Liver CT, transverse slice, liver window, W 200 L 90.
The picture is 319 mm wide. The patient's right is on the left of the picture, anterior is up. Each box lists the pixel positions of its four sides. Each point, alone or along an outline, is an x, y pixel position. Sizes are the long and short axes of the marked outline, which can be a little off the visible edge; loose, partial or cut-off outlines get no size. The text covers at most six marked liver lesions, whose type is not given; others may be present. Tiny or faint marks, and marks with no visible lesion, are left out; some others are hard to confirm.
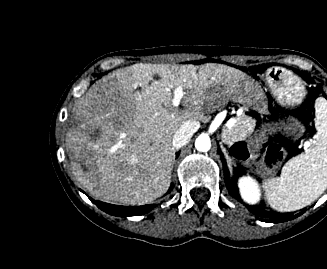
On this image: This slice shows at least six marked areas, which belong to at least four liver lesions. (1a) Slightly hypoattenuating part in the right hepatic lobe, at (111, 105). (2) Hypoattenuating lesion in the liver, at (203, 100). (1b) Hypoattenuating part in the right hepatic lobe, at (86, 157). (1c) Lobulated hypoattenuating part, in the right hepatic lobe, at (93, 134). (3) Hypoattenuating lesion, in the right lobe, posteriorly, at (123, 167). (4) Hypoattenuating focal lesion, 8 x 6 mm, in the liver, within left=153, top=74, right=159, bottom=79. At this size, lesion 4 is too small to characterize. Part 1a measures about 90 HU against about 105 HU in the liver around it.
Conclusion: Multiple liver lesions. All are hypoattenuating to the liver.